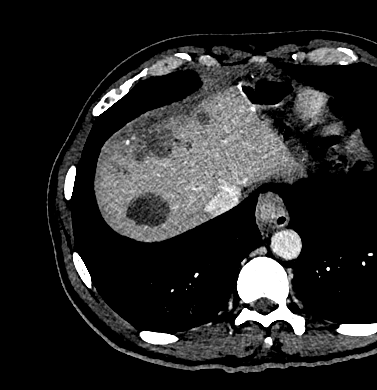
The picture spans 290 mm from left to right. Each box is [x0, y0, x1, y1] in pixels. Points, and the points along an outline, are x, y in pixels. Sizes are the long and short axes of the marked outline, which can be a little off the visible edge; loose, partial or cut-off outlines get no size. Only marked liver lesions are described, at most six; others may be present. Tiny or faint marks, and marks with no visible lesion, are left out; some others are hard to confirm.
Portal venous abdominal CT, transverse slice, liver window, W 200 L 100.
Findings: At least three marked liver lesions are seen on this slice. (1) Hypoattenuating lesion, mainly in the right lobe, abutting the liver capsule, at (150, 136). (2) Hypoattenuating lesion, 34 by 26 mm, in the right liver lobe, within [126, 192, 169, 225]. (3) 10 by 9 mm round poorly enhancing, hypoattenuating lesion in the liver, within [197, 112, 208, 123]. Lesion 1 is hypoattenuating to the liver parenchyma by about 40 HU (65 versus 105 HU).
Summary: Multiple liver lesions. All are hypoattenuating to the liver.